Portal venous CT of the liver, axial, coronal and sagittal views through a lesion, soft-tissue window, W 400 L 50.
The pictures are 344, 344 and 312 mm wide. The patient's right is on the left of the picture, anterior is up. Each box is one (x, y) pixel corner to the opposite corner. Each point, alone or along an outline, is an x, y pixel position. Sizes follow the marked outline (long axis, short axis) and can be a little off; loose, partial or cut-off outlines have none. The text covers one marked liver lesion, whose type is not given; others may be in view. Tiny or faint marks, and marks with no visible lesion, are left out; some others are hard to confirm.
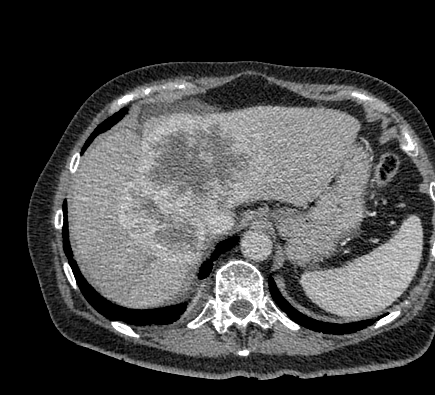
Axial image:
Lesion with heterogeneous enhancement in the liver, about 118 by 84 mm. It enhances only in part, measuring from about 20 to 135 HU. Position: (121, 117) to (246, 262).
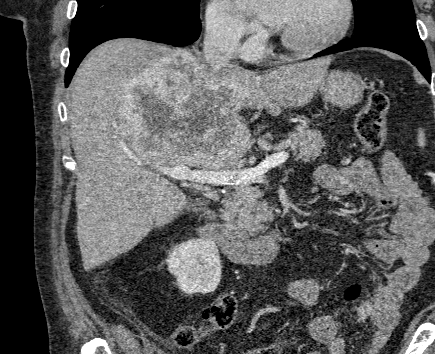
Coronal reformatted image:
Position: (174, 106).
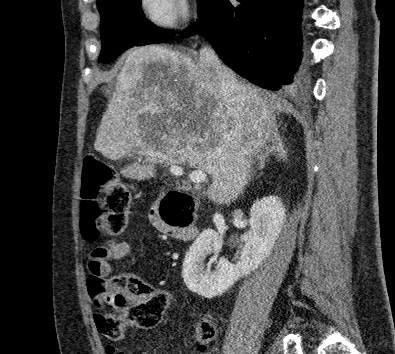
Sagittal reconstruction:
Location on the image: (179, 114).
IMPRESSION: Lesion with heterogeneous enhancement in the liver.